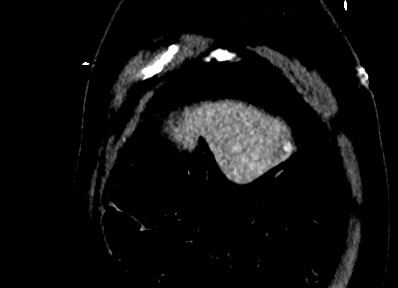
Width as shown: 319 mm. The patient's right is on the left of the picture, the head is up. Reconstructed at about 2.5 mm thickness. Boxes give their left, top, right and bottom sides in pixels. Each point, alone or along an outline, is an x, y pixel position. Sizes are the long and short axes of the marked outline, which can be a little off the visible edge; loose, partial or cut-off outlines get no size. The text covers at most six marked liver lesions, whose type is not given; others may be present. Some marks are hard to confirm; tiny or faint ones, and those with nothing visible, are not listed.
Abdominal CT with intravenous contrast, portal venous phase, coronal reformatted image, liver window.
This plane shows a hyperattenuating focal lesion in the left lobe, about 0.8 cm. It is too small to characterize. Location on the image: left=282, top=142, right=292, bottom=150.